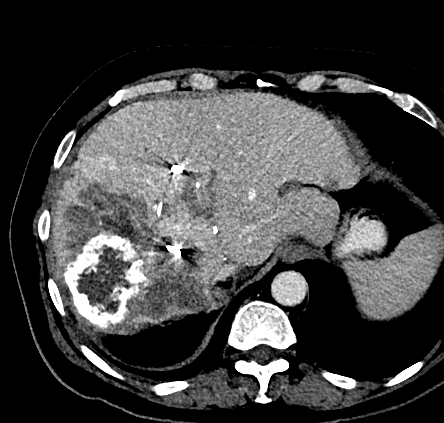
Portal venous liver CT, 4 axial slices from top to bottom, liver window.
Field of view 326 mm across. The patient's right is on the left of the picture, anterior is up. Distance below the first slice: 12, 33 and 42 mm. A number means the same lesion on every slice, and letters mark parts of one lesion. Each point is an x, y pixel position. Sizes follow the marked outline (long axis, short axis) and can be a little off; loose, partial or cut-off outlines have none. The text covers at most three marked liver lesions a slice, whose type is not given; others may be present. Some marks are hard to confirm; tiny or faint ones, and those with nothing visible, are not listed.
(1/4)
At least three marked liver lesions are seen on this slice. (1) Large heterogeneous mass mainly in the right lobe, subcapsular, at (136, 278). (2) Hypoattenuating focal lesion in the liver, at (189, 197). This slice passes near its lower end. (3) Hypoattenuating lesion in the right liver lobe, at (69, 174). It is larger on the slices below. A markedly hyperattenuating focus of over 1000 HU lies within lesion 1.
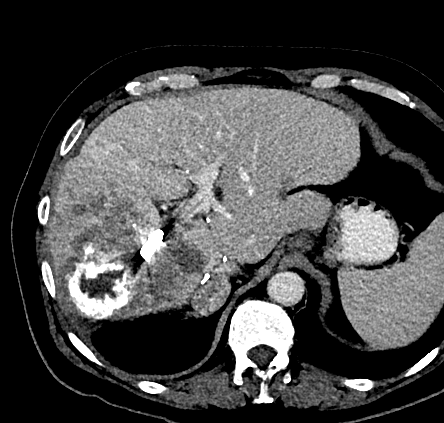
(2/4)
(1) This slice shows a large lesion mainly in the right lobe, subcapsular. It lies at (122, 275).
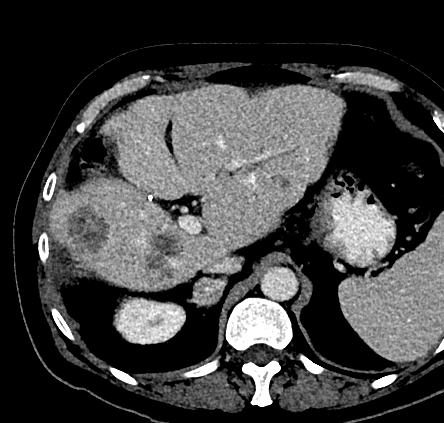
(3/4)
There are four marked areas on this slice; they are parts of three liver lesions. (1a) Large part, in the right hepatic lobe, subcapsular, at (113, 298). (1b) 3.5 x 3.1 cm round hypoattenuating part in the right lobe, at (87, 230). (4) Hypoattenuating lesion, 0.8 cm, in the left lobe, at (284, 183). At this size, lesion 4 is too small to characterize.
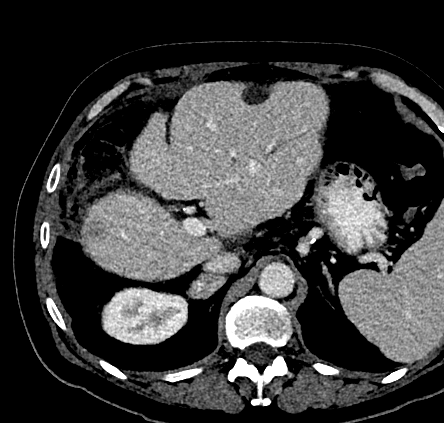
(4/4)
This slice shows at least two marked liver lesions. (5) Round hypoattenuating lesion, 2.0 x 1.7 cm, in the left liver lobe, subcapsular, at (255, 93). (1) Hypoattenuating lesion, in the right lobe, at (92, 229). This slice passes near its lower end. Lesion 5 measures about 20 HU against about 105 HU in the liver around it. It is well defined.
Impression: These slices show five marked liver lesions in both lobes.